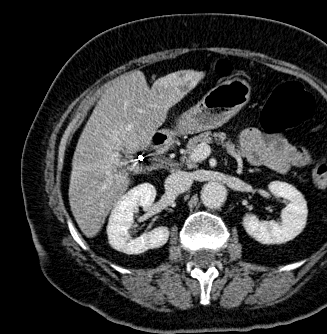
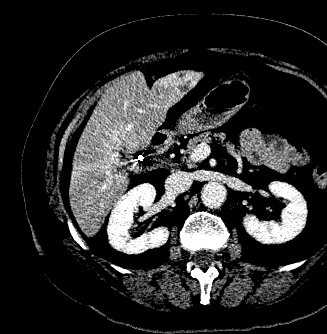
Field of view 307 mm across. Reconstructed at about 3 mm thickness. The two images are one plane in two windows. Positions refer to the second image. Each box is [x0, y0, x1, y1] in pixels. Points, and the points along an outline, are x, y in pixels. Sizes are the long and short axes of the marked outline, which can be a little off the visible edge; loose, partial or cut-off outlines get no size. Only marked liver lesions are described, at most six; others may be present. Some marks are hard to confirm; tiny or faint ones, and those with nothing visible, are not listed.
Portal venous liver CT, axial image, shown in an abdominal window and a narrow liver window.
This slice shows three marked liver lesions. (1) Hypoattenuating focal lesion, in the right hepatic lobe, at (118, 168). (2) Hypoattenuating focal lesion in the left hepatic lobe, at (184, 87). (3) 5 mm hypoattenuating focal lesion in the left lobe, subcapsular, outline 181,72 183,73 183,75 179,76 179,73. Lesion 3 is too small to characterize.